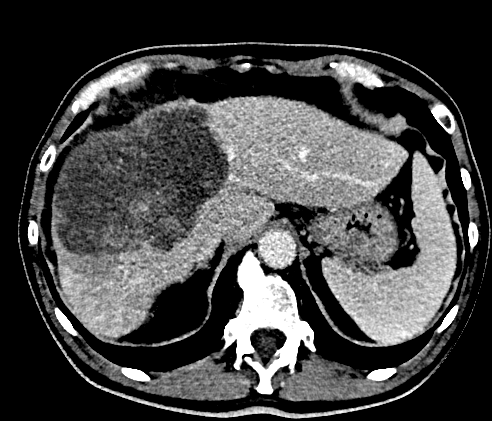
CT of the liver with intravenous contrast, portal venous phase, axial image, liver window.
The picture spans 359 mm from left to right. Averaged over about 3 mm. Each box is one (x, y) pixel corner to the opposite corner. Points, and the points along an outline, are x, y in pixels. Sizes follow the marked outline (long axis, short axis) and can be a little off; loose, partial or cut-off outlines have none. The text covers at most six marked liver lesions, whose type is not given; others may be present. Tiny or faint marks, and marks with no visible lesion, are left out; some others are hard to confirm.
Description: Oval poorly enhancing, hypoattenuating lesion mainly in the right lobe, about 14.4 x 10.1 cm. It measures about 35 HU against about 85 HU in the liver around it. Position: (54, 106) to (227, 256).
Summary: Oval poorly enhancing, hypoattenuating lesion, 14.4 cm, mainly in the right lobe.